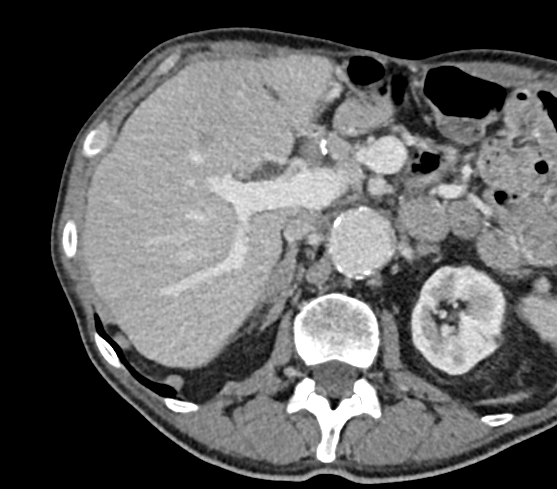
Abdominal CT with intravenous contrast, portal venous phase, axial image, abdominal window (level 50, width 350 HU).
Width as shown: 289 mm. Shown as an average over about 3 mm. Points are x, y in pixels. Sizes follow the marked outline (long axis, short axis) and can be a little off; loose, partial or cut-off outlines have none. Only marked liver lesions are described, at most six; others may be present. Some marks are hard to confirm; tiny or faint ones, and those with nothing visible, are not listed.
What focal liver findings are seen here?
A hypoattenuating lesion is seen in the liver.
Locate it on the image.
Position: (205, 138).